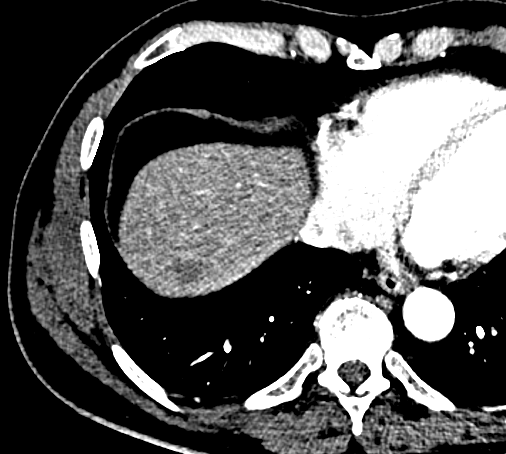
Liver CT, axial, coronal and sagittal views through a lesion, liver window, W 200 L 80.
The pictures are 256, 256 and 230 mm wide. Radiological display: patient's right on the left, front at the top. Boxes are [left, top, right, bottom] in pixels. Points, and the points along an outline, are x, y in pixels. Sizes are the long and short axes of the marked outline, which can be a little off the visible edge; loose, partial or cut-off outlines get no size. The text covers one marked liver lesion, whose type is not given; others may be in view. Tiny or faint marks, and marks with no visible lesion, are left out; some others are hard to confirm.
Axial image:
Hypoattenuating lesion in the right hepatic lobe, about 14 by 11 mm. It is hypoattenuating to the liver parenchyma by about 35 HU (60 versus 95 HU). Its edge follows 178,260 192,262 198,266 198,272 192,280 182,282 177,278 173,270 173,264.
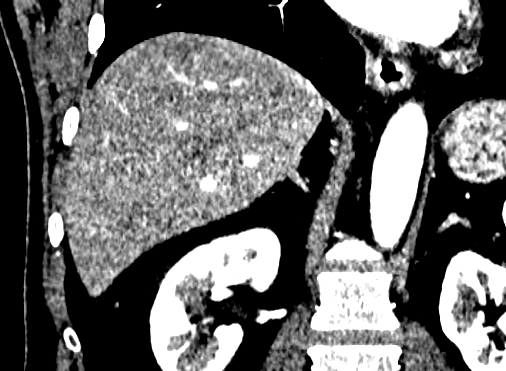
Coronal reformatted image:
14 by 11 mm. Outline: 187,39 196,41 198,48 189,60 180,60 174,54 173,47 175,43 186,41.
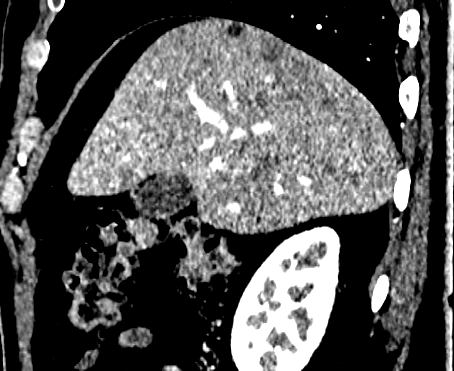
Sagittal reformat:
12 by 10 mm. Outline: 265,41 277,41 281,45 281,54 276,60 265,60 261,56 260,49.
Conclusion: The lesion spans 14 mm transverse, 12 mm anteroposterior and 11 mm craniocaudal, volume about 0.81 mL.